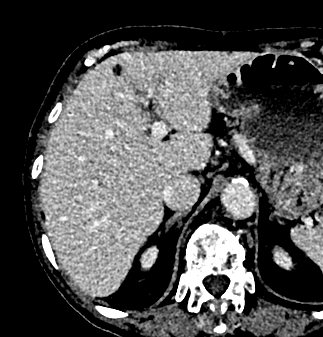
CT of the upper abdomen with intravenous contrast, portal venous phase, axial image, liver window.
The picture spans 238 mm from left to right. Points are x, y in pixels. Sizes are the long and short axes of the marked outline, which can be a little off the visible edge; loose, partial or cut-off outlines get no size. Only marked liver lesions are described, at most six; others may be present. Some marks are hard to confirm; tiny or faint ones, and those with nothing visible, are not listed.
Description: Hypoattenuating lesion in the liver, about 9 mm. Location on the image: (117, 69).
Conclusion: Hypoattenuating lesion in the liver, 9 mm on this slice.